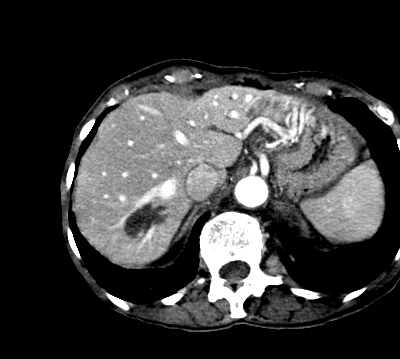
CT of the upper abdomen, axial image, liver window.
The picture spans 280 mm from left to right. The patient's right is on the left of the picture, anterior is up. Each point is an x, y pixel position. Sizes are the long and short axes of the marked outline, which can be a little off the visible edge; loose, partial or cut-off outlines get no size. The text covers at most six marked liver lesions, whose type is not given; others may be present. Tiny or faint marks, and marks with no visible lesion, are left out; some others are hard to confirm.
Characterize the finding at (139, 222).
Hypoattenuating lesion in the right lobe, about 3.1 x 1.8 cm. It measures about 50 HU against about 125 HU in the liver around it.
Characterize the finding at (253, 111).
Hypoattenuating focal lesion in the left hepatic lobe. It is larger on the slices above.